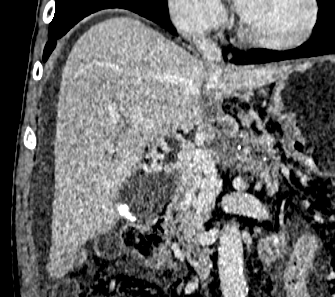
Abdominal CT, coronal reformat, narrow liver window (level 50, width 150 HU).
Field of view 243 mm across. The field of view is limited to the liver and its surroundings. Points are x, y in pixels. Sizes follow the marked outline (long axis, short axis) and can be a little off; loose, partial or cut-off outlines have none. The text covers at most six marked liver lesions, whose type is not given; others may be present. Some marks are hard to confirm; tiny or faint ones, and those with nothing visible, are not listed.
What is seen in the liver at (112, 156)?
Hypoattenuating lesion in the right hepatic lobe.
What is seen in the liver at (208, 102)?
Hypoattenuating focal lesion in the liver. It measures about 45 HU against about 75 HU in the liver around it.